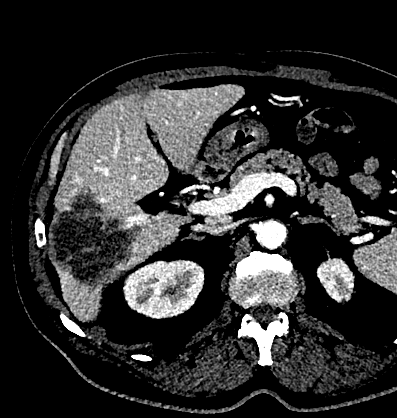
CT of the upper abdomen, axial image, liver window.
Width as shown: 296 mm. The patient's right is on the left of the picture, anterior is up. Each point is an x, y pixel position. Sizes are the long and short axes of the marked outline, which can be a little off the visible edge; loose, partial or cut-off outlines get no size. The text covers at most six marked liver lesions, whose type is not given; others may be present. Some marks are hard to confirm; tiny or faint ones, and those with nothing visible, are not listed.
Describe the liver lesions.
This slice shows a hypoattenuating lesion in the right hepatic lobe, about 7.1 x 6.4 cm.
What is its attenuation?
It is hypoattenuating to the liver parenchyma by about 70 HU (35 versus 105 HU).